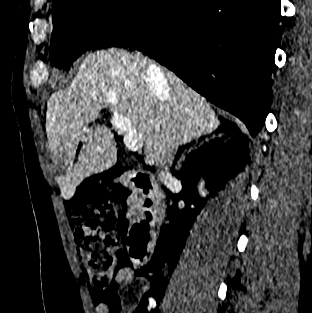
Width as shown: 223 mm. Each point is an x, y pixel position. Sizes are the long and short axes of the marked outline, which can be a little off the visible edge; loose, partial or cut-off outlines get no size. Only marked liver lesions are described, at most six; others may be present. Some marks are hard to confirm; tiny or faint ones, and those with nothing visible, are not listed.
Portal venous abdominal CT, sagittal reformat, liver window.
An ovoid hypoattenuating focal lesion is seen in the liver; it measures about 15 x 10 mm on this plane. It measures about 70 HU against about 100 HU in the liver around it. Position: (57, 162).